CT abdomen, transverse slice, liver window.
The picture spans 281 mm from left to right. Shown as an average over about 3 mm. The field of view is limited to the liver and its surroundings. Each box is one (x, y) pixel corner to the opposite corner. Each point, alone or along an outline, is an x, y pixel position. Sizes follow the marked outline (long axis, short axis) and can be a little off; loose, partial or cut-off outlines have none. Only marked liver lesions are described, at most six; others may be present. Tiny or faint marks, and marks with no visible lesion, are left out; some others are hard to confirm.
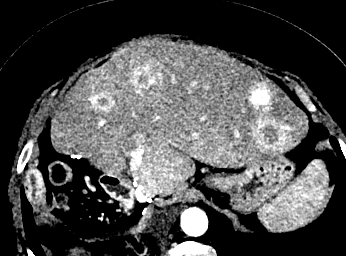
{"findings": "Four marked liver lesions are seen on this slice. (1) 21 x 19 mm rounded mildly hypoattenuating lesion in the liver, within (258, 123) to (280, 143). (2) Slightly hyperattenuating lesion, in the liver, at (141, 79). (3) Hyperattenuating focal lesion, 16 x 14 mm, in the liver, within (93, 95) to (111, 111). (4) Round hyperattenuating focal lesion, 15 x 14 mm, in the liver, within (252, 89) to (267, 104).", "appearance": "Lesion 1's attenuation is about 70 HU; the adjacent liver is about 80 HU.", "impression": "Four liver lesions on this slice."}